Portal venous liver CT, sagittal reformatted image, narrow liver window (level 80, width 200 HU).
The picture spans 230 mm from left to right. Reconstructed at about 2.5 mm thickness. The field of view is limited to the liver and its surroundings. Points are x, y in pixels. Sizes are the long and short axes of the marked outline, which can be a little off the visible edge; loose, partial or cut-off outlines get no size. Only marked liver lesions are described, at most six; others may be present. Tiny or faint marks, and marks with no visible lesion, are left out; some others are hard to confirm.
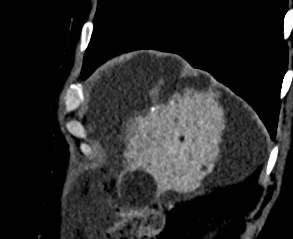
Findings: At least three marked liver lesions are seen on this plane. (1) Hypoattenuating lesion, 0.6 cm, in the right liver lobe, at (181, 138). (2) Hypoattenuating focal lesion, 0.5 cm, in the right lobe, toward the back, at (203, 168). (3) Hypoattenuating lesion, 0.3 cm, in the right hepatic lobe, at (175, 118). At this size, all are too small to characterize.
Conclusion: Multiple liver lesions in the right lobe, up to 6 mm here. All are hypoattenuating to the liver.